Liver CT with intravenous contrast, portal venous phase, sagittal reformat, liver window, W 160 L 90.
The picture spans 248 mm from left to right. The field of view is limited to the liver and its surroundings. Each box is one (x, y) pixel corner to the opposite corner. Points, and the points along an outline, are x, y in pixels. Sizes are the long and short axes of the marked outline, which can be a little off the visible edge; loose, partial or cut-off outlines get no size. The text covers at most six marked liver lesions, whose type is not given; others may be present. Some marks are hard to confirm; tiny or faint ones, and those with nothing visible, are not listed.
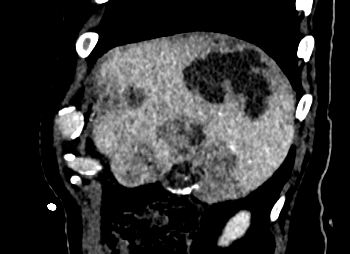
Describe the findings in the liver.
At least four marked liver lesions are seen on this plane. (1) Large lobulated hypoattenuating mass, in the right hepatic lobe, subcapsular, at (185, 158). (2) 65 by 49 mm hypoattenuating lesion in the right lobe, subcapsular, within (183, 37) to (271, 119). (3) Hypoattenuating focal lesion, in the right liver lobe, toward the front, at (108, 101). (4) 18 by 15 mm poorly enhancing, hypoattenuating lesion in the right hepatic lobe, within (123, 86) to (144, 108).
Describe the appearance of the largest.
Lesion 1's attenuation is about 75 HU; the adjacent liver is about 105 HU. It is partially enhancing, ranging from about 30 to 105 HU. It could be a cluster of lesions or two adjacent lesions that have merged.